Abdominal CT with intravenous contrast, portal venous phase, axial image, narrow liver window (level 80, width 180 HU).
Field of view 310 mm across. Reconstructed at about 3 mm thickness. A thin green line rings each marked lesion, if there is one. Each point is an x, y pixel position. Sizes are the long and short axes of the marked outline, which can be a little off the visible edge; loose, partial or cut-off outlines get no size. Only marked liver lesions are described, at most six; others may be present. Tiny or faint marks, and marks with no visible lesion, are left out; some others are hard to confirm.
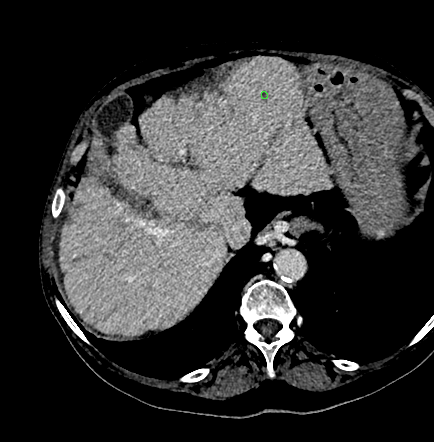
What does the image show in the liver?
There is a hypoattenuating lesion in the left liver lobe, measuring about 4 mm. It is too small to characterize.